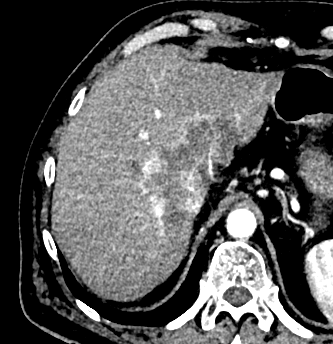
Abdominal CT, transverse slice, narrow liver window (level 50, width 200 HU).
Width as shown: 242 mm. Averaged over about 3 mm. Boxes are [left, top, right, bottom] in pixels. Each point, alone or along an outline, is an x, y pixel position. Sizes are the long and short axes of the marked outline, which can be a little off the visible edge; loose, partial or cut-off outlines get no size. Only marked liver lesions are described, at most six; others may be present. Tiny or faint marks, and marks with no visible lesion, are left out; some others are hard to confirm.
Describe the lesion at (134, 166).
Hypoattenuating focal lesion in the right lobe, about 7 x 5 mm.
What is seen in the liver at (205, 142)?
Large hypoattenuating mass in the liver. Its attenuation is about 50 HU; the adjacent liver is about 75 HU. Its outline is notched, as when neighboring lesions touch.